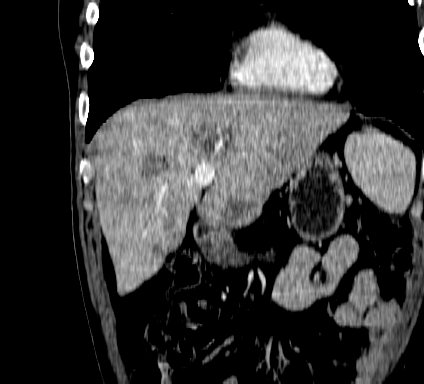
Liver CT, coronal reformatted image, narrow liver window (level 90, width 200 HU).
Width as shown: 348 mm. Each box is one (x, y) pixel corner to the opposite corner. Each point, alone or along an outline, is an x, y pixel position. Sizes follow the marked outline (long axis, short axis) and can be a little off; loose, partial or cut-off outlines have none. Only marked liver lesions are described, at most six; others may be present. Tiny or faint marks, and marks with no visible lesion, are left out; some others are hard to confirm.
{"findings": "This plane shows at least four marked areas, which belong to at least two liver lesions. (1a) Hypoattenuating part in the liver, at (154, 164). This plane passes near its edge. (1b) Hypoattenuating part in the liver, at (206, 140). This plane passes near its edge. (2) 18 by 15 mm hypoattenuating lesion in the left liver lobe, outline 229,201 243,201 244,209 241,215 238,216 238,218 228,218 228,216 226,215 225,210. (1c) Hypoattenuating part, in the left hepatic lobe, at (225, 142). This plane passes near its edge.", "appearance": "Part 1a measures about 75 HU against about 110 HU in the liver around it.", "impression": "Multiple liver lesions. All are hypoattenuating to the liver."}